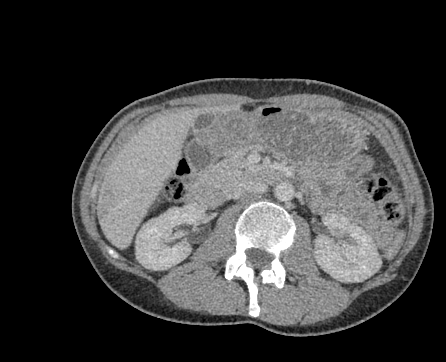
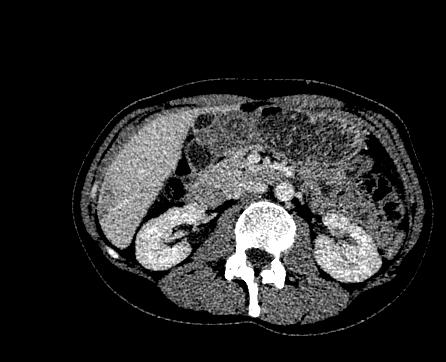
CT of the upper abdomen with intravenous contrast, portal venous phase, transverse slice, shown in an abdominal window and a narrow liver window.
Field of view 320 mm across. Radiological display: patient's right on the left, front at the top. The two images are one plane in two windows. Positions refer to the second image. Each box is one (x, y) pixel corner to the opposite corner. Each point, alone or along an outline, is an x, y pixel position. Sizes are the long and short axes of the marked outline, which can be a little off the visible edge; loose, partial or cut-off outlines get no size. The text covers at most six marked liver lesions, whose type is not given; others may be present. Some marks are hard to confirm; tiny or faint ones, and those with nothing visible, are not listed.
This slice shows a hypoattenuating lesion in the right lobe. This slice passes near its upper end. Location on the image: (109, 192).